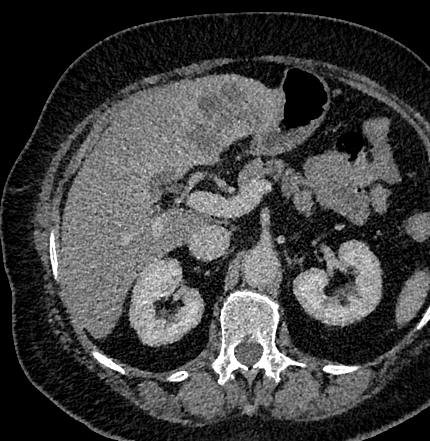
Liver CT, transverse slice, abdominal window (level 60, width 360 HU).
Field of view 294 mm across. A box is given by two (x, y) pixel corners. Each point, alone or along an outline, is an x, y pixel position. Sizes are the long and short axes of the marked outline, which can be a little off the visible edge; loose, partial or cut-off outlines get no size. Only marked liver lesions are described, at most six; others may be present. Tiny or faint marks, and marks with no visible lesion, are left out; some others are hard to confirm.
{"findings": "This slice shows two marked liver lesions. (1) 5.5 x 4.6 cm hypoattenuating lesion in the left liver lobe, within (188, 78)-(261, 153). (2) Hypoattenuating lesion, in the liver, at (157, 181). This slice passes near its upper end.", "appearance": "Lesion 1 is hypoattenuating to the liver parenchyma by about 25 HU (45 versus 70 HU).", "impression": "Two liver lesions, the largest 5.5 cm on this slice."}